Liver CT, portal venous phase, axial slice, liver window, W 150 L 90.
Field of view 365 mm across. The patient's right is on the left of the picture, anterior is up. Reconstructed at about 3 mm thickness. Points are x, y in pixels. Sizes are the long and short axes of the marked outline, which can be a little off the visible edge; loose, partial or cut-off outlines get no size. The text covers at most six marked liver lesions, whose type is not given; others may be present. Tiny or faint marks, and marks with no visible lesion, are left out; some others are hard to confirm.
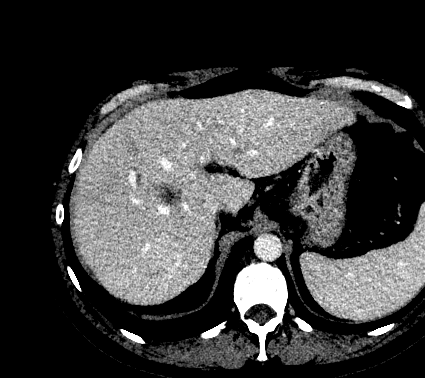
Description: There is a hypoattenuating, poorly enhancing lesion in the right liver lobe, measuring about 1.9 x 1.5 cm. It is hypoattenuating to the liver parenchyma by about 50 HU (60 versus 110 HU).
Impression: Hypoattenuating, poorly enhancing lesion, 1.9 cm, in the right liver lobe.